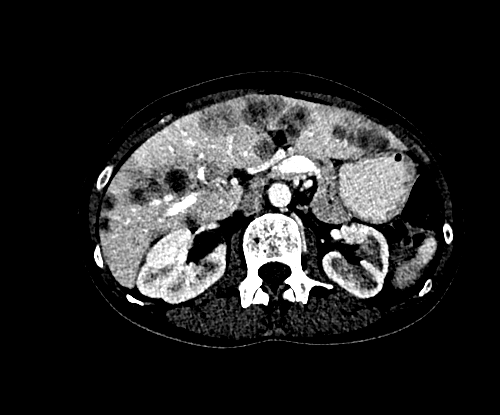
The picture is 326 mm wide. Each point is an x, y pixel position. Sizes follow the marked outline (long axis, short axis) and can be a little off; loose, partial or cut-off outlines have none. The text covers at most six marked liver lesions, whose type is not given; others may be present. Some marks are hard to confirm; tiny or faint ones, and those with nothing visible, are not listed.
Liver CT, portal venous phase, axial slice, liver window.
Description: This slice shows at least six marked liver lesions. (1) Large hypoattenuating lesion in the liver, at (282, 121). (2) Large lobulated hypoattenuating mass lesion, in the right hepatic lobe, at (180, 180). (3) Hypoattenuating lesion, 38 by 17 mm, mostly in the left hepatic lobe, at (368, 141). (4) Poorly enhancing, hypoattenuating lesion, 10 by 8 mm, in the right lobe, at (109, 202). (5) Hypoattenuating focal lesion, 7 mm, in the right hepatic lobe, at (104, 224). (6) Hypoattenuating focal lesion, 6 mm, in the right liver lobe, at (190, 221). At this size, lesions 5 and 6 are too small to characterize. Lesion 1's attenuation is about 95 HU; the adjacent liver is about 150 HU. It is partially enhancing. It may consist of adjoining lesions.
IMPRESSION: Multiple liver lesions in both lobes. All are hypoattenuating to the liver.